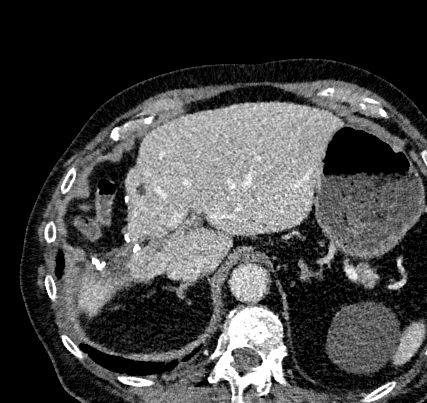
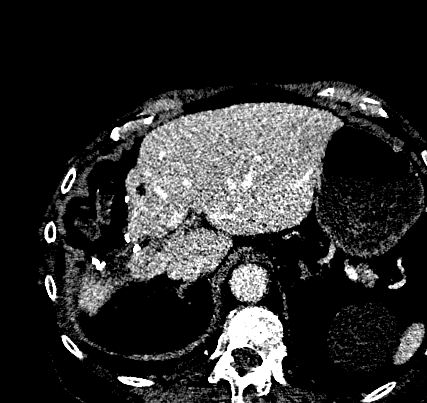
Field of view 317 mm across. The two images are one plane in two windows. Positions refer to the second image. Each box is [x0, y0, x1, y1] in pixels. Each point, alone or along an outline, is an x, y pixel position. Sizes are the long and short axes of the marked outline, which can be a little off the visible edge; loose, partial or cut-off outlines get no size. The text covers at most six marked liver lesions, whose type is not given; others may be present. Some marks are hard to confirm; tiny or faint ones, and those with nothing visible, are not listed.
Portal venous abdominal CT, transverse slice, soft-tissue window, then liver window.
{"findings": "Hypoattenuating focal lesion in the liver, about 0.8 x 0.6 cm. It is too small to characterize.", "position": "Its edge follows 140,185 144,187 143,194 139,194 137,192 137,187.", "impression": "Hypoattenuating focal lesion, 8 mm, in the liver."}